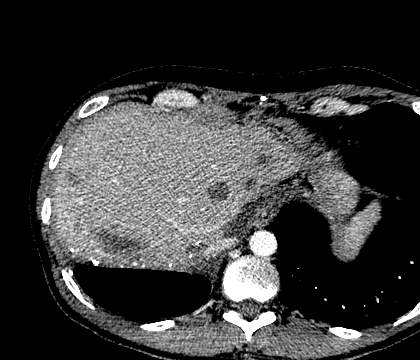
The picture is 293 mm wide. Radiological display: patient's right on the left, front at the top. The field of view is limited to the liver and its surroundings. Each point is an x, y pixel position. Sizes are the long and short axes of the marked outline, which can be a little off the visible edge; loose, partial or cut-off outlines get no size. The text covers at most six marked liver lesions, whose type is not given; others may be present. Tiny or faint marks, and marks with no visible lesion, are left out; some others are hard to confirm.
Liver CT, axial image, liver window, W 200 L 70.
On this image: This slice shows five marked liver lesions. (1) 32 x 19 mm oval hypoattenuating lesion in the right lobe, posteriorly, at (126, 248). (2) Hypoattenuating lesion, 16 x 13 mm, in the liver, at (218, 191). (3) 7 mm hypoattenuating lesion in the liver, at (250, 183). (4) Hypoattenuating lesion, 8 x 6 mm, in the right lobe, at (73, 179). (5) Hypoattenuating focal lesion, 6 mm, in the left hepatic lobe, at (263, 160). At this size, lesions 3 and 5 are too small to characterize. Lesion 1 measures about 45 HU against about 85 HU in the liver around it.
Impression: Multiple liver lesions in both lobes, up to 3.2 cm here. All are hypoattenuating to the liver.